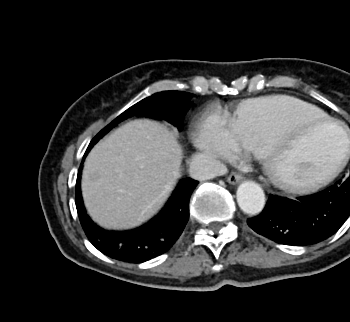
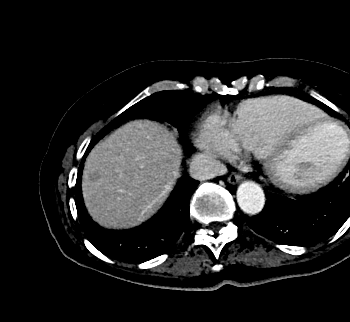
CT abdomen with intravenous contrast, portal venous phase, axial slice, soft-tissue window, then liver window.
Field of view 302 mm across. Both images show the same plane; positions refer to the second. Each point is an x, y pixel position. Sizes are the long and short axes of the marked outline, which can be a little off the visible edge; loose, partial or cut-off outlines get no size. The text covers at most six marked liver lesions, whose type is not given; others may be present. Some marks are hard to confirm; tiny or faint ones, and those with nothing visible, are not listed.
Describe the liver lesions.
There is a mildly hypoattenuating lesion in the right hepatic lobe.
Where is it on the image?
Location on the image: (94, 175).